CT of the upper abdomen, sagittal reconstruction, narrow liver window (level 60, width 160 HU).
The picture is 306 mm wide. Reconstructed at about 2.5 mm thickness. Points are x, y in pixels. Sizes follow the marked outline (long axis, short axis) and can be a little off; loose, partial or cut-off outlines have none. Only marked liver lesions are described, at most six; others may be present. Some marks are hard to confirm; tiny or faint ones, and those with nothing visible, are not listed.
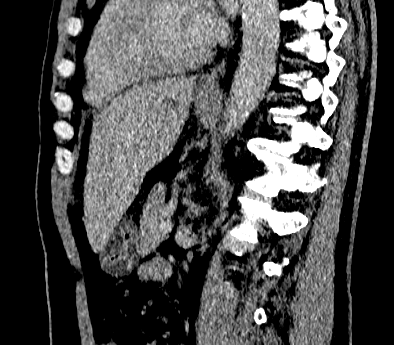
- Findings: Ovoid hypoattenuating lesion in the left liver lobe, about 1.1 x 0.7 cm.
- Appearance: Its attenuation is about 40 HU; the adjacent liver is about 70 HU.
- Position: It lies at (172, 103).
- Impression: Ovoid hypoattenuating lesion in the left liver lobe, up to 1.1 cm here.